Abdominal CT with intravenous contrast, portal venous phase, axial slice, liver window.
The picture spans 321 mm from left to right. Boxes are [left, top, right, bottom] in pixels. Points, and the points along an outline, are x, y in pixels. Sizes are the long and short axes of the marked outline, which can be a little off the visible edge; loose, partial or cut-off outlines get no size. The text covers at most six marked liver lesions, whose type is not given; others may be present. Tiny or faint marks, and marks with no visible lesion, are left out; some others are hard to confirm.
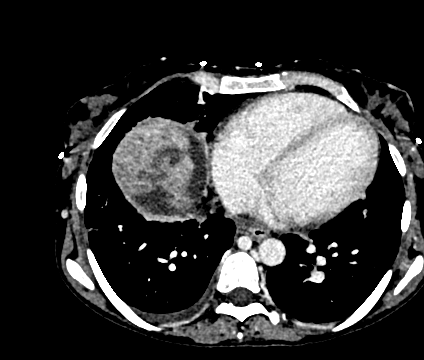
On this image: There is a hypoattenuating mass mainly in the right lobe. This slice passes near its upper end. It is hypoattenuating to the liver parenchyma by about 25 HU (60 versus 85 HU). It is partially enhancing, ranging from about 30 to 85 HU. It could be a cluster of lesions or two adjacent lesions that have merged. Location on the image: (155, 175).
IMPRESSION: Hypoattenuating mass mainly in the right lobe on this slice.